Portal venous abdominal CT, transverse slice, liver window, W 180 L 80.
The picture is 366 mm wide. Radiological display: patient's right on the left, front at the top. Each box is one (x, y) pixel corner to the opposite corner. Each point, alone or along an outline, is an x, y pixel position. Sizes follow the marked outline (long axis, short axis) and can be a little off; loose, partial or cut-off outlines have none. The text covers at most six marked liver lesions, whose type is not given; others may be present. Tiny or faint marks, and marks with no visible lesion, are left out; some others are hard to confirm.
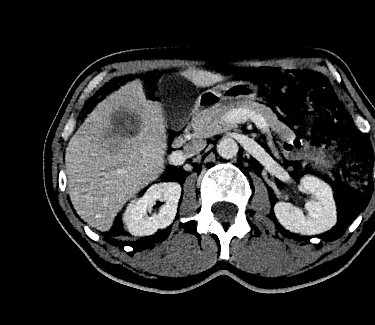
On this image: There is a lobulated poorly enhancing, hypoattenuating mass in the right hepatic lobe. It is larger on the slices above. Its attenuation is about 55 HU; the adjacent liver is about 90 HU. Its outline is notched, as when neighboring lesions touch. It lies at (125, 123).
Summary: Lobulated poorly enhancing, hypoattenuating mass in the right hepatic lobe on this slice.